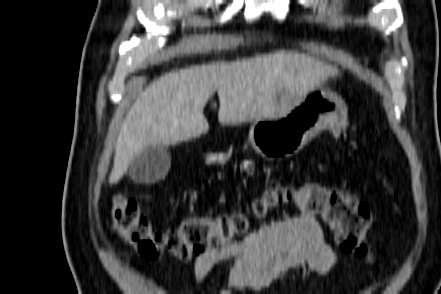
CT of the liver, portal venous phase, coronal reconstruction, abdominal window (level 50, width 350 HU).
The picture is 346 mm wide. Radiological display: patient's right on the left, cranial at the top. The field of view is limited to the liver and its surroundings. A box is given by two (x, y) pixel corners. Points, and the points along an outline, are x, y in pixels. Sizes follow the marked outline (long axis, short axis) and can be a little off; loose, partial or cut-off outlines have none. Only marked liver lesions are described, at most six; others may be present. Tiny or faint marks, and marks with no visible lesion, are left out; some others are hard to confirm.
- Findings: A lobulated hypoattenuating, poorly enhancing focal lesion is seen in the left liver lobe, subcapsular.
- Appearance: Its attenuation is about 50 HU; the adjacent liver is about 80 HU. It could be a cluster of lesions or two adjacent lesions that have merged.
- Position: (281, 97).
- Impression: Lobulated hypoattenuating, poorly enhancing focal lesion in the left liver lobe on this plane.